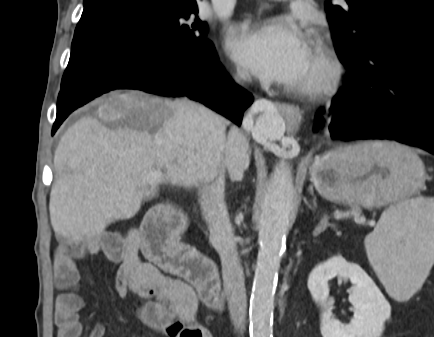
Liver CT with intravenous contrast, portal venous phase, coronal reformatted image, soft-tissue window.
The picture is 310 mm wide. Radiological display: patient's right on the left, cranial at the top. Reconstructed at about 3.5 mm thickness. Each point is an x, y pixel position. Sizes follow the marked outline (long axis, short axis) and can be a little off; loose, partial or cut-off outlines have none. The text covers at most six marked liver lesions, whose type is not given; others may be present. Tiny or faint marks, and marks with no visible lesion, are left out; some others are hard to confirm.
Findings: There is a poorly enhancing, hypoattenuating lesion in the right lobe, measuring about 5.3 x 2.3 cm. Its attenuation is about 50 HU; the adjacent liver is about 90 HU.
Impression: Poorly enhancing, hypoattenuating lesion in the right lobe, up to 5.3 cm here.